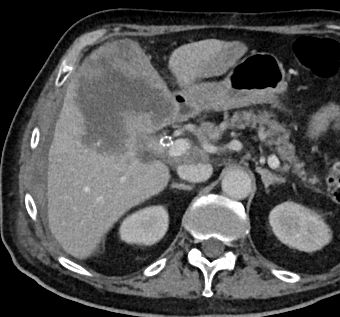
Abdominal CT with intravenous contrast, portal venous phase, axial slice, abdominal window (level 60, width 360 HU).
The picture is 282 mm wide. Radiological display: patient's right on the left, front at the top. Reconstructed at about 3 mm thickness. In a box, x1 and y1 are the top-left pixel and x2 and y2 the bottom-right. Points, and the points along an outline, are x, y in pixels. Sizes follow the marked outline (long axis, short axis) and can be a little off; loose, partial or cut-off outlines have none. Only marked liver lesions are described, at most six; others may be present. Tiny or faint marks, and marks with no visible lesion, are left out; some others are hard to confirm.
FINDINGS: A hypoattenuating, poorly enhancing lesion is seen in the liver; it measures about 10.3 x 8.0 cm overall on this slice. It measures about 35 HU against about 90 HU in the liver around it. It may consist of adjoining lesions. It lies within x1=74 y1=40 x2=175 y2=161.
IMPRESSION: Hypoattenuating, poorly enhancing lesion in the liver, up to 10.3 cm here.